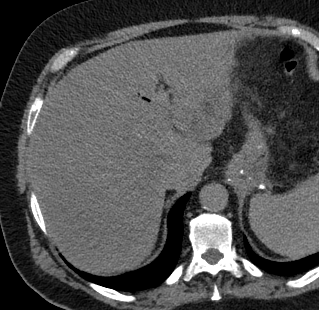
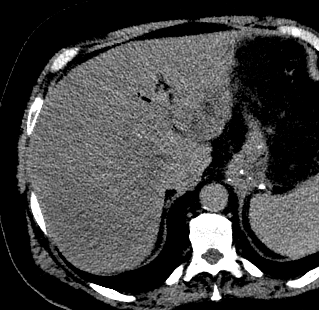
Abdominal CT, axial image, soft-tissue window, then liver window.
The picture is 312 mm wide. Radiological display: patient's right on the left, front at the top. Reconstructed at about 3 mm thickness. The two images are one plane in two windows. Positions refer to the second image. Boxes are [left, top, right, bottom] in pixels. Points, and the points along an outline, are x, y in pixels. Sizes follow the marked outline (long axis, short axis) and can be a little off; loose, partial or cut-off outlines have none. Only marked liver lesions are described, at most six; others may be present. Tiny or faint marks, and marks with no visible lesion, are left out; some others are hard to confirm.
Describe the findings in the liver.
There is a lesion in the left lobe, subcapsular.
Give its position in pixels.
It lies at (212, 113).